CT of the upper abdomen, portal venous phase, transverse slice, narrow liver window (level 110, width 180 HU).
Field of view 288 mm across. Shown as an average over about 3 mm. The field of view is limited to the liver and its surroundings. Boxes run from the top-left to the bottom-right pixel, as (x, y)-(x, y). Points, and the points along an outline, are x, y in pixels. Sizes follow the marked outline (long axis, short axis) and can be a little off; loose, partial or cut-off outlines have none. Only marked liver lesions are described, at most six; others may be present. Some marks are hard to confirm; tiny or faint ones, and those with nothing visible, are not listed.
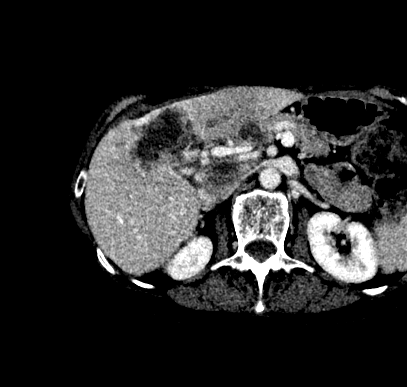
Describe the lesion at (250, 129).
Poorly enhancing, hypoattenuating lesion in the liver. It measures about 50 HU against about 110 HU in the liver around it. It is well circumscribed.
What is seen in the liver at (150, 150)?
Hypoattenuating lesion mostly in the right hepatic lobe. It measures about 55 HU against about 125 HU in the liver around it. It enhances only in part, measuring from about 25 to 100 HU. Its outline is notched, as when neighboring lesions touch.